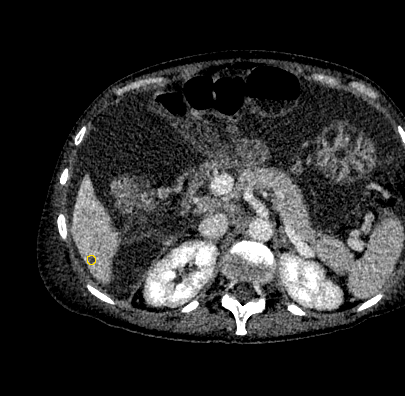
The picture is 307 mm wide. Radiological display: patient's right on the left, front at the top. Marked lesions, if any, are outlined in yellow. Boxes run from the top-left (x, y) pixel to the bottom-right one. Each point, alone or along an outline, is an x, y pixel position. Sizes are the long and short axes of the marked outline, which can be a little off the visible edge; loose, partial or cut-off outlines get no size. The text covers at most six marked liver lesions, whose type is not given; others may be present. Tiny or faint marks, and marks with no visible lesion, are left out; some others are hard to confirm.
Portal venous abdominal CT, axial slice, narrow liver window (level 90, width 200 HU).
{"findings": "There is a hypoattenuating lesion in the right hepatic lobe, posteriorly, measuring about 6 mm. At this size it is too small to characterize.", "impression": "Hypoattenuating lesion, 6 mm, in the right hepatic lobe."}